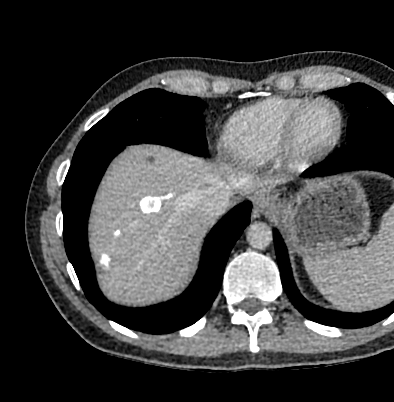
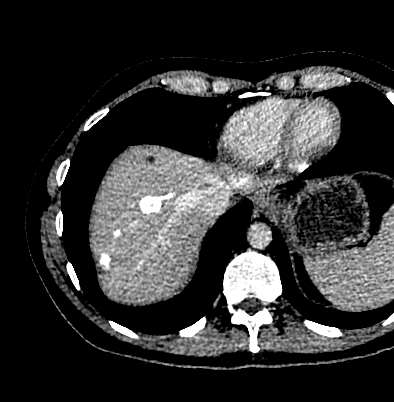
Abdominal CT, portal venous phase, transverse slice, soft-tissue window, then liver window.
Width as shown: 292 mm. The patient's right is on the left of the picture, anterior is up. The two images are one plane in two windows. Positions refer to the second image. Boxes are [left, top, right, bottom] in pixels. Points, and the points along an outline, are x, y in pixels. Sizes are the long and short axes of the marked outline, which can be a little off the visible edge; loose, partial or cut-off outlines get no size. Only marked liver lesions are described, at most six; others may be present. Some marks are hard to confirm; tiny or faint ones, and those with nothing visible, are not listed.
Three marked liver lesions are seen on this slice. (1) 1.6 x 1.4 cm round markedly hyperattenuating focal lesion in the right liver lobe, outline 148,195 156,196 160,200 160,205 158,209 154,212 145,212 140,207 141,199 144,196. (2) Markedly hyperattenuating lesion, 0.9 cm, in the right hepatic lobe, posteriorly, outline 102,255 106,255 109,258 109,262 106,266 102,266 99,263 99,258. (3) Hypoattenuating focal lesion, 0.6 cm, in the right liver lobe, outline 149,156 153,157 154,160 152,162 147,161 146,159. At this size, lesion 3 is too small to characterize. A markedly hyperattenuating focus of over 500 HU lies within lesion 1 at (144, 203).